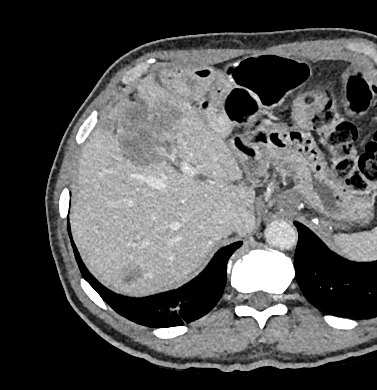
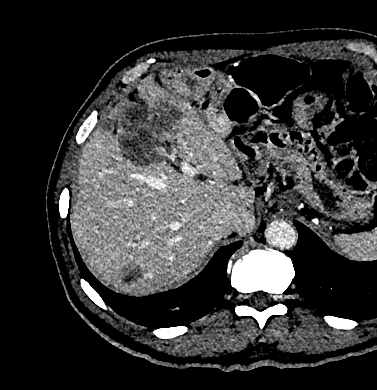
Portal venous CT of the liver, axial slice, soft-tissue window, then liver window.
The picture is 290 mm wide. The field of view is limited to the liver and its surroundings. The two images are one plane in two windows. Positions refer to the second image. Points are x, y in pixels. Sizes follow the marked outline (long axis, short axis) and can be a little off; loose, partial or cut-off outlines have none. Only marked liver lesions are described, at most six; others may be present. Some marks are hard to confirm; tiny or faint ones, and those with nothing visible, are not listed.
- Findings: Two marked liver lesions are seen on this slice. (1) Poorly enhancing, hypoattenuating lesion, 6.4 x 5.0 cm, mainly in the right lobe, at (144, 131). (2) Poorly enhancing, hypoattenuating lesion, 1.7 x 1.5 cm, in the right lobe, toward the back, at (130, 274).
- Appearance: Lesion 1 measures about 60 HU against about 110 HU in the liver around it.
- Impression: Multiple liver lesions in the right lobe, up to 6.4 cm here.